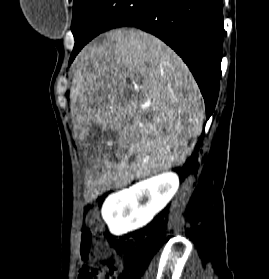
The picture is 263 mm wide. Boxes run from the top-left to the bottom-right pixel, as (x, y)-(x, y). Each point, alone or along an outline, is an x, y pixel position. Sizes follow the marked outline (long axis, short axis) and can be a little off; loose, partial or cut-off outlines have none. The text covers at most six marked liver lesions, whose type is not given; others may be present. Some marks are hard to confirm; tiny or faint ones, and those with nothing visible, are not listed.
CT of the upper abdomen, sagittal reformatted image, liver window, W 200 L 90.
This plane shows at least four marked areas, which belong to at least two liver lesions. (1a) Large hypoattenuating part in the right lobe, at (107, 86). (1b) Lobulated hypoattenuating part in the right hepatic lobe, posteriorly, at (183, 135). (1c) Hypoattenuating part in the right hepatic lobe, at (147, 116). (2) Hypoattenuating lesion in the right liver lobe, at (164, 130). Part 1a measures about 85 HU against about 105 HU in the liver around it. It is heterogeneous, ranging from about 50 to 110 HU. It could be a cluster of lesions or two adjacent lesions that have merged.